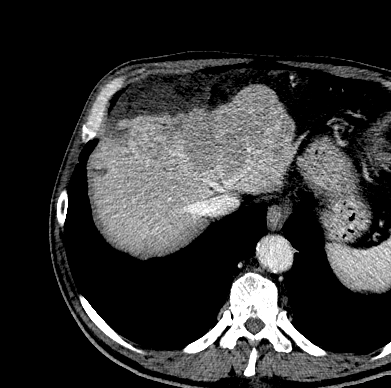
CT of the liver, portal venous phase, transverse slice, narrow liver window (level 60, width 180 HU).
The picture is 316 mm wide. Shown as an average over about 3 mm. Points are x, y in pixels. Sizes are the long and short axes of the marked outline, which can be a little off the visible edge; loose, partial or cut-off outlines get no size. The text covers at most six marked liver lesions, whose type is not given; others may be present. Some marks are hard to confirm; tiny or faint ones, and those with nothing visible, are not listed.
On this image: At least three marked liver lesions are seen on this slice. (1) Lobulated slightly hypoattenuating lesion, 10.1 x 5.2 cm overall, mainly in the left lobe, at (210, 142). (2) Hypoattenuating lesion, in the right liver lobe, at (123, 132). (3) 1.0 x 0.6 cm ovoid hypoattenuating lesion in the right lobe, at (101, 171). Lesion 1 measures about 65 HU against about 80 HU in the liver around it. Its outline is notched, as when neighboring lesions touch.
IMPRESSION: Multiple liver lesions in both lobes, up to 10.1 cm here. All are hypoattenuating to the liver.